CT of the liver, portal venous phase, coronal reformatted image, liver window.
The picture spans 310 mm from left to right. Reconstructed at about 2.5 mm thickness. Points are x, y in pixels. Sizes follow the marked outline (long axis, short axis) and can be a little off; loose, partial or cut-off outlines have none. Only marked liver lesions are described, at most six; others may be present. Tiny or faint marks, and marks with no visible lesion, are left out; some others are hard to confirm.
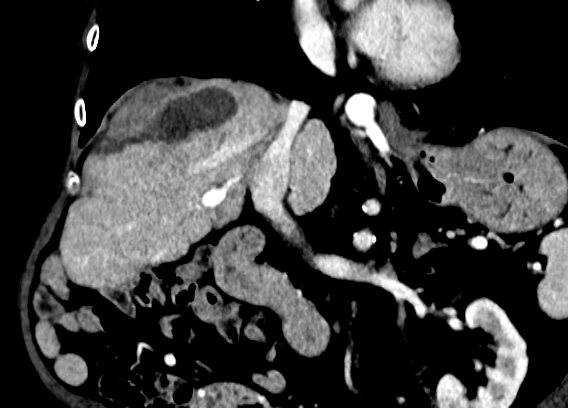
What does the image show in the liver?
A poorly enhancing, hypoattenuating mass lesion is seen in the right hepatic lobe; it measures about 50 x 25 mm on this plane.
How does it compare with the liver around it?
It is hypoattenuating to the liver parenchyma by about 70 HU (45 versus 115 HU). Its margin is well defined.